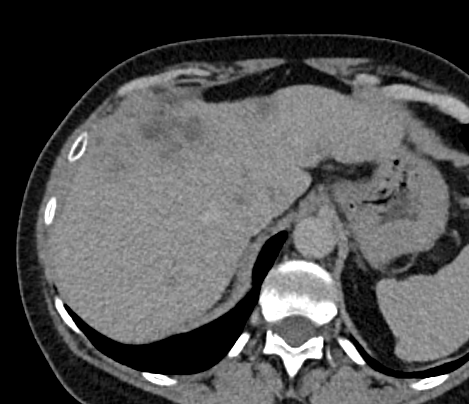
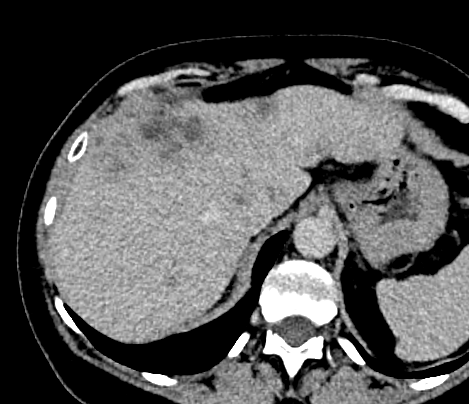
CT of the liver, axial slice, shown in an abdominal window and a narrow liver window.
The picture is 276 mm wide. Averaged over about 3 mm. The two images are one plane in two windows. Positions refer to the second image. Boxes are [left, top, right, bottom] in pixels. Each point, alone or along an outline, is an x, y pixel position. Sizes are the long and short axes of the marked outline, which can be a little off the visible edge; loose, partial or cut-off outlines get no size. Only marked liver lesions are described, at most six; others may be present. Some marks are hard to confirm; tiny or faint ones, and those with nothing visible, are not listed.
Five focal liver lesions are marked on this slice. (1) Large lobulated hypoattenuating lesion, mainly in the right lobe, at (164, 133). It is larger on the slices below. (2) Hypoattenuating lesion, in the left liver lobe, abutting the liver capsule, at (264, 107). (3) Hypoattenuating lesion, 7 mm, in the liver, within [236, 195, 246, 204]. (4) Hypoattenuating focal lesion, in the left liver lobe, at (319, 149). This slice passes near its upper end. (5) 6 mm hypoattenuating focal lesion in the right liver lobe, posteriorly, within [167, 276, 176, 286]. Lesions 3 and 5 are too small to characterize. Lesion 1 measures about 55 HU against about 75 HU in the liver around it. Its outline is notched, as when neighboring lesions touch.